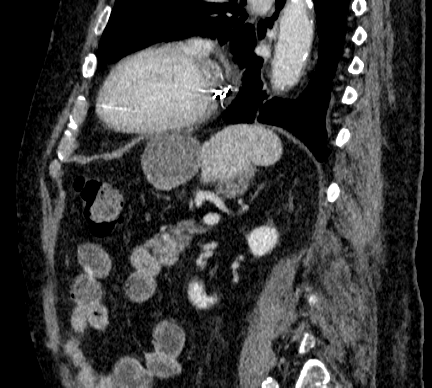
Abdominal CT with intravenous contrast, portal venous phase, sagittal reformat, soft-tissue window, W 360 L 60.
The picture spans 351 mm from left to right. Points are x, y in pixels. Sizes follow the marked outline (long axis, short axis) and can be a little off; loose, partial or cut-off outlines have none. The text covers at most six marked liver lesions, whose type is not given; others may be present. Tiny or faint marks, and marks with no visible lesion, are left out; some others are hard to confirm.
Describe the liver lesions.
Mass in the left liver lobe, about 5.0 x 4.3 cm.
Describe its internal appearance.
It is partially enhancing, ranging from about 20 to 70 HU.